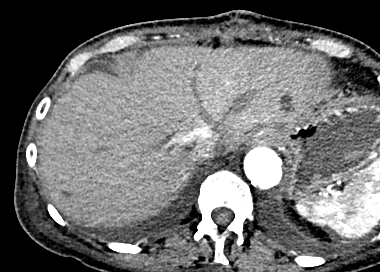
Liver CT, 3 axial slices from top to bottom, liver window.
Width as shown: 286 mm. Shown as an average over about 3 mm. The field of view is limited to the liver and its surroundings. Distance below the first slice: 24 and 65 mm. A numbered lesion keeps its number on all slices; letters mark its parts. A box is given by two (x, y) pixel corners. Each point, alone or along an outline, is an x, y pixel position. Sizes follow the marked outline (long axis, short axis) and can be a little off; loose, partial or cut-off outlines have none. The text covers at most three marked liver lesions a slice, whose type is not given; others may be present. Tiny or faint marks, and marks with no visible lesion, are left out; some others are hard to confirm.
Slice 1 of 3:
This slice shows at least two marked liver lesions. (1) 12 by 8 mm oval hypoattenuating lesion in the left liver lobe, within (281, 95)-(291, 110). (2) Hypoattenuating lesion, 7 by 5 mm, in the right lobe, posteriorly, within (62, 191)-(70, 197). Lesion 1's attenuation is about 20 HU; the adjacent liver is about 70 HU.
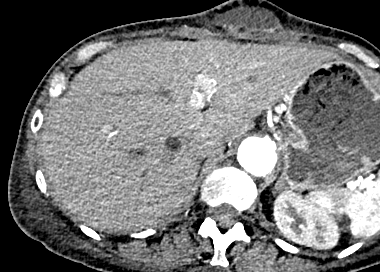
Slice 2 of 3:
(3) There is a round hypoattenuating lesion in the liver, measuring about 12 by 11 mm. It is hypoattenuating to the liver parenchyma by about 55 HU (5 versus 60 HU). Position: (165, 137)-(180, 150).
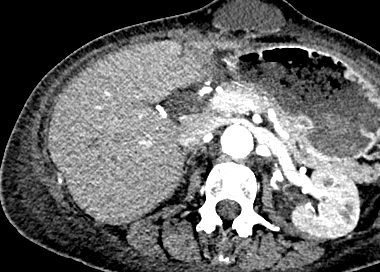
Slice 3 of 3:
No focal liver lesion is marked on this slice. The liver measures about 65 HU.
Impression: These slices show three marked liver lesions in both lobes. The largest is 1.2 x 1.1 x 1.2 cm in extent (transverse x anteroposterior x craniocaudal), about 0.87 mL.